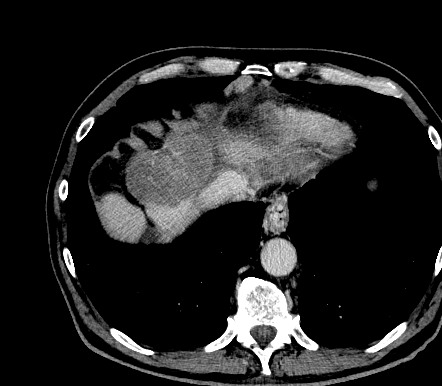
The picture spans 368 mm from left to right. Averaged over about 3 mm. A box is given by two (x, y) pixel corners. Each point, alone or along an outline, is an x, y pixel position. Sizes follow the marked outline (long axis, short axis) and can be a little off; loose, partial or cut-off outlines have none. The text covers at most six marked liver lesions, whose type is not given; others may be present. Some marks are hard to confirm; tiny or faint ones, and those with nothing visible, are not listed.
Abdominal CT, axial slice, narrow liver window (level 60, width 200 HU).
On this image: There is a large hypoattenuating lesion in the liver. It is hypoattenuating to the liver parenchyma by about 20 HU (50 versus 70 HU). It lies at (163, 182).
Summary: Large hypoattenuating lesion in the liver.